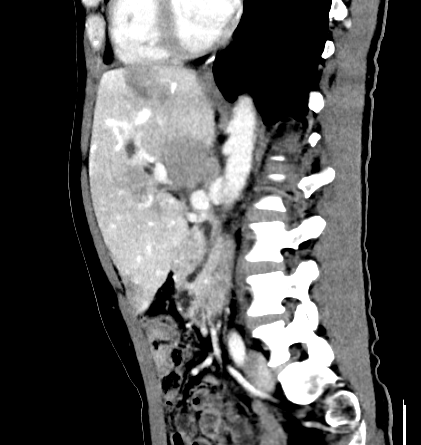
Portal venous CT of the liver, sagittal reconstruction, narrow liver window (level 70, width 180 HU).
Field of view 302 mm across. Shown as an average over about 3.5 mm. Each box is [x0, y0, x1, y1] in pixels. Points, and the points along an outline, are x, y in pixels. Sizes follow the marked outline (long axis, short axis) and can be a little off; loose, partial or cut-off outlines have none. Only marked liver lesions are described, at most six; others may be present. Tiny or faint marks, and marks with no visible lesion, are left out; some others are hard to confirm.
Description: This plane shows five marked areas, which belong to four liver lesions. (1) Rounded hypoattenuating mass, 3.6 x 3.4 cm, mostly in the left hepatic lobe, outline 181,137 188,137 194,139 195,141 201,142 206,147 208,154 209,173 205,178 191,184 179,183 175,181 172,178 166,161 168,145 175,139. (2) 3.6 x 2.7 cm oval lesion in the left liver lobe, outline 139,61 152,62 156,68 158,82 167,90 167,96 163,101 143,101 142,99 136,97 126,84 124,70 134,62. (3a) Part in the left liver lobe, at (133, 180). (3b) Hypoattenuating part, 1.0 x 0.8 cm, in the left hepatic lobe, outline 127,143 132,143 135,146 135,152 131,156 128,156 125,152 125,146. (4) Hypoattenuating lesion, in the left hepatic lobe, at (133, 289). Lesion 1 is hypoattenuating to the liver parenchyma by about 25 HU (85 versus 110 HU).
Conclusion: Multiple liver lesions in the left lobe.